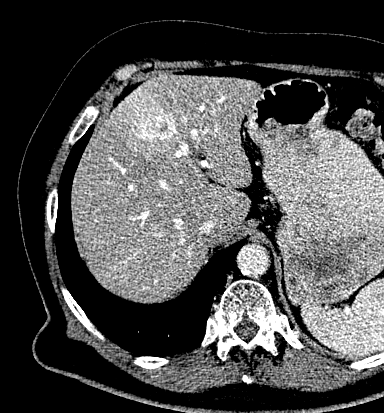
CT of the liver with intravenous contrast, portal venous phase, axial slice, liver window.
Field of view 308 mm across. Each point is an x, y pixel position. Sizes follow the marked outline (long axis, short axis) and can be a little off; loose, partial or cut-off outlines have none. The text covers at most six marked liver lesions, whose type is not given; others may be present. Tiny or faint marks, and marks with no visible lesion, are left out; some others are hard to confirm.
Heterogeneously enhancing focal lesion in the liver. This slice passes near its upper end. It ranges from about 75 to 150 HU. Location on the image: (152, 129).